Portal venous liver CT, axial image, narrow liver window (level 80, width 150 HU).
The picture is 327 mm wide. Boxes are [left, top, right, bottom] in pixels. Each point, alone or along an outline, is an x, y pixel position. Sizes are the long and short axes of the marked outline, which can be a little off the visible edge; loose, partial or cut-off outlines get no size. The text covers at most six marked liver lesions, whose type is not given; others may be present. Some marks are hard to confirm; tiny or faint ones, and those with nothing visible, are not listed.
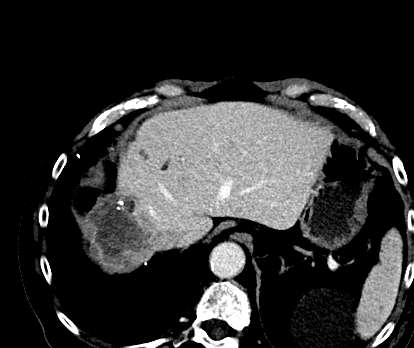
On this image: At least two marked liver lesions are seen on this slice. (1) Hypoattenuating lesion, 5.7 x 4.4 cm, in the liver, within [89, 195, 146, 266]. (2) Hypoattenuating focal lesion in the liver, at (165, 166). This slice passes near its lower end. Lesion 1's attenuation is about 50 HU; the adjacent liver is about 90 HU. A markedly hyperattenuating focus of over 300 HU lies within it at (121, 202).
IMPRESSION: Multiple liver lesions, up to 5.7 cm here.